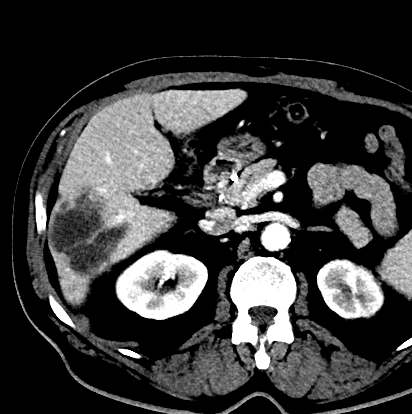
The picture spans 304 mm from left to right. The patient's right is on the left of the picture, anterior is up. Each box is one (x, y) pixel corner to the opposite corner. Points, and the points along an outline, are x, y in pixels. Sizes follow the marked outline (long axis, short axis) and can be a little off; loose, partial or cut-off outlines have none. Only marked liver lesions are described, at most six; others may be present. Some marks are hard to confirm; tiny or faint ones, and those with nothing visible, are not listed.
Abdominal CT, portal venous phase, axial slice, liver window, W 150 L 70.
- Findings: A hypoattenuating mass is seen in the right lobe; it measures about 6.5 x 5.8 cm on this slice.
- Appearance: It is hypoattenuating to the liver parenchyma by about 70 HU (30 versus 100 HU). It is partially enhancing, ranging from about 15 to 70 HU.
- Position: It lies within (49, 188) to (128, 275).
- Impression: Hypoattenuating mass in the right lobe, up to 6.5 cm here.